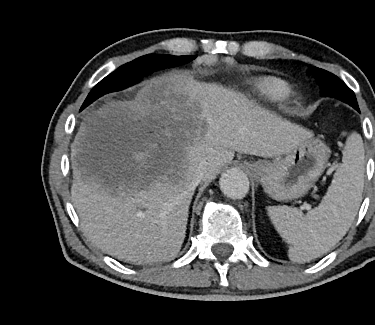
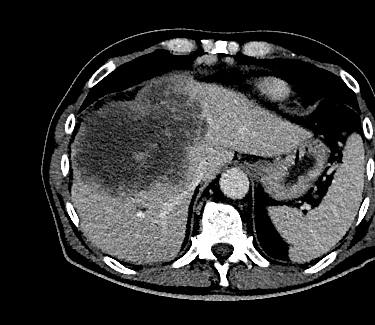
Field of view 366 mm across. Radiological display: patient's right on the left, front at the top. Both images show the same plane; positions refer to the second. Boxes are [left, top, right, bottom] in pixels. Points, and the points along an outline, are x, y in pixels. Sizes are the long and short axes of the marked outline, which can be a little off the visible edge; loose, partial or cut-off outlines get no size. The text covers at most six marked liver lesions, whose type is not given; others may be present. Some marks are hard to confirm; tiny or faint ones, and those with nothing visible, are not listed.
CT of the upper abdomen, portal venous phase, axial image, shown in an abdominal window and a narrow liver window.
A poorly enhancing, hypoattenuating mass is seen mainly in the right lobe; it measures about 138 x 100 mm on this slice. Its attenuation is about 40 HU; the adjacent liver is about 90 HU. Its edge follows 173,76 198,99 207,123 203,138 187,150 188,182 183,187 157,187 141,190 133,196 114,197 84,181 74,165 73,156 80,129 88,116 111,104 137,100 161,80.